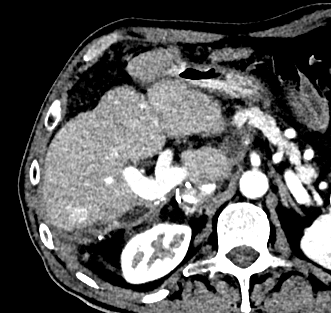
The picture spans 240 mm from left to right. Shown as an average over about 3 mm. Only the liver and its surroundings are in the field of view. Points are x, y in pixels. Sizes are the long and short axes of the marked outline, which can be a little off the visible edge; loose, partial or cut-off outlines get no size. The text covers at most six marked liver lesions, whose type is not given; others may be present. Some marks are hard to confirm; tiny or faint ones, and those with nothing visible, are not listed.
CT abdomen, axial slice, liver window, W 180 L 60.
Description: This slice shows a hyperattenuating focal lesion in the right liver lobe, posteriorly. It is hyperattenuating to the liver parenchyma by about 30 HU (115 versus 85 HU). Location on the image: (80, 216).
Summary: Hyperattenuating focal lesion in the right liver lobe.